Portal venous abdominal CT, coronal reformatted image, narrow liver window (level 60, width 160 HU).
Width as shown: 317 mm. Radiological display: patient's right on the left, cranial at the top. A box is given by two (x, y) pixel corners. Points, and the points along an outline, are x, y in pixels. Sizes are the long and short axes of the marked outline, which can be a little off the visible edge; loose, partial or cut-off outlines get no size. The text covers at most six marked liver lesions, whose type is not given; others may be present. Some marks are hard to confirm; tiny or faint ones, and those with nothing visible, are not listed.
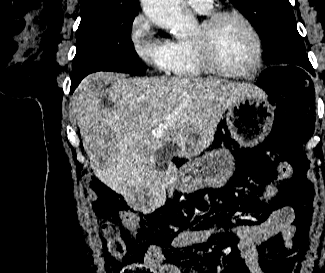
FINDINGS: This plane shows five marked areas, which belong to four liver lesions. (1) Oval faintly hypoattenuating lesion, 4.5 x 3.0 cm, in the right lobe, within (84, 123)-(116, 167). (2) Hypoattenuating mass, mainly in the right lobe, at (106, 91). (3) 3.1 x 2.6 cm round mildly hypoattenuating lesion in the liver, abutting the liver capsule, within (127, 185)-(155, 212). (4a) Ovoid hypoattenuating, poorly enhancing part in the liver, at (163, 156). Only its margin lies in this plane. (4b) Oval hypoattenuating part in the left lobe, at (193, 143). This plane passes near its edge. Lesion 1's attenuation is about 65 HU; the adjacent liver is about 80 HU.
Conclusion: Multiple liver lesions in both lobes. All are hypoattenuating to the liver.